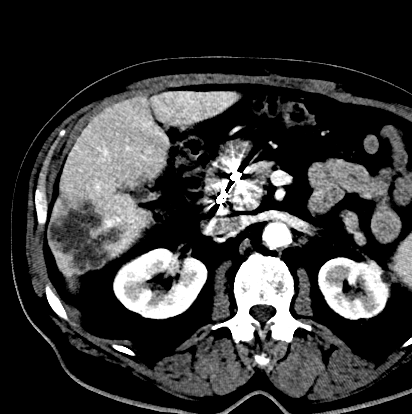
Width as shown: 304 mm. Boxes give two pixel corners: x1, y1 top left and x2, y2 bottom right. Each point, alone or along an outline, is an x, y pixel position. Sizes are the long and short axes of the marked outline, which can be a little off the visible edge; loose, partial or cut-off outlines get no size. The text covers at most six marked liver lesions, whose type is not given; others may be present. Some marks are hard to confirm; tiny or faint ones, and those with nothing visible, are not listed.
CT of the liver, portal venous phase, transverse slice, liver window.
A hypoattenuating lesion is seen in the right hepatic lobe, subcapsular; it measures about 5.6 x 5.3 cm on this slice. It measures about 35 HU against about 100 HU in the liver around it. It is partially enhancing, ranging from about 20 to 80 HU. Its edge follows 82,198 87,198 96,205 103,218 105,228 121,227 123,228 123,233 120,239 111,247 109,257 102,264 81,271 72,266 67,255 55,249 49,237 49,228 59,211 62,201 75,201.